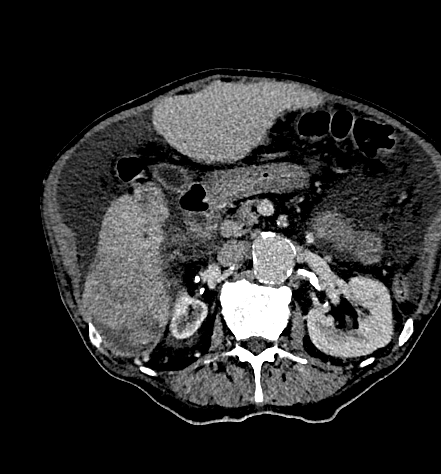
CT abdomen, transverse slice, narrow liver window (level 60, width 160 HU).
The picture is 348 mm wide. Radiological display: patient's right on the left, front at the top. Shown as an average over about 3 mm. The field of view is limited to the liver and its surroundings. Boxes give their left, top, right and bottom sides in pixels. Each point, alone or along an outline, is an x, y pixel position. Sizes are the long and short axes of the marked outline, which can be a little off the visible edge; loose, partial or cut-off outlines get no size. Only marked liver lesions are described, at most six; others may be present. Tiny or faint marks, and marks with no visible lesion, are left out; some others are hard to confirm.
FINDINGS: This slice shows a hypoattenuating mass in the right liver lobe, posteriorly. This slice passes near its lower end. Its attenuation is about 35 HU; the adjacent liver is about 60 HU. It could be a cluster of lesions or two adjacent lesions that have merged. Location on the image: (123, 339).
IMPRESSION: Hypoattenuating mass in the right liver lobe on this slice.